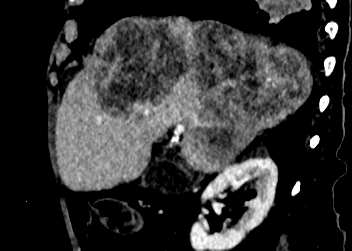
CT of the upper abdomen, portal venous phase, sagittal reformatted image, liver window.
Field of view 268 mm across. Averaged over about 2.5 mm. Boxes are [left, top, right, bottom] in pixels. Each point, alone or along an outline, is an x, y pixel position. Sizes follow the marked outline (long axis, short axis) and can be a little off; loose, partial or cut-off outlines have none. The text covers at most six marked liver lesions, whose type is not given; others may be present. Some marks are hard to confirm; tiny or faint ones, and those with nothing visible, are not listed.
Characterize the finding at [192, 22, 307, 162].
Hypoattenuating mass in the right liver lobe, subcapsular, about 108 by 83 mm. Its attenuation is about 70 HU; the adjacent liver is about 105 HU. It enhances only in part, measuring from about 35 to 100 HU.
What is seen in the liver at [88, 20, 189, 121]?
Hypoattenuating lesion in the liver, about 82 by 65 mm. It is hypoattenuating to the liver parenchyma by about 55 HU (55 versus 110 HU). It is partially enhancing, ranging from about 30 to 95 HU.